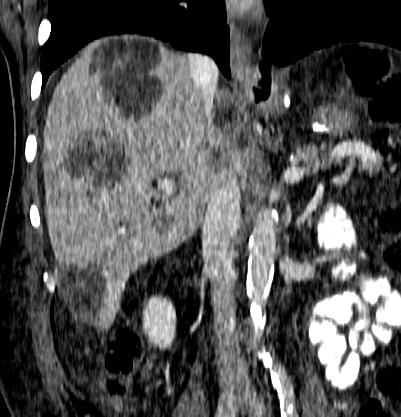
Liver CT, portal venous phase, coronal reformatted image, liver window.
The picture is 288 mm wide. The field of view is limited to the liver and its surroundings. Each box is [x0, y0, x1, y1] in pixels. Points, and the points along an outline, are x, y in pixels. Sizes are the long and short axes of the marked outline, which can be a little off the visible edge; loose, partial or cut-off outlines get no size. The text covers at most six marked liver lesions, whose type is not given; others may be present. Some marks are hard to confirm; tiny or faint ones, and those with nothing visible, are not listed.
On this image: There are five marked areas on this plane; they are parts of four liver lesions. (1a) 64 x 51 mm poorly enhancing, hypoattenuating part in the right liver lobe, subcapsular, within [91, 36, 162, 119]. (2) Poorly enhancing, hypoattenuating lesion, 48 x 36 mm, in the right hepatic lobe, within [63, 134, 128, 188]. (3) Poorly enhancing, hypoattenuating mass, 46 x 37 mm, in the right hepatic lobe, within [56, 262, 108, 319]. (1b) Lobulated hypoattenuating part in the liver, at (235, 133). (4) Hypoattenuating focal lesion, 16 x 13 mm, in the right liver lobe, within [152, 214, 170, 233]. Part 1a measures about 40 HU against about 105 HU in the liver around it.
Summary: Multiple liver lesions. All are hypoattenuating to the liver.